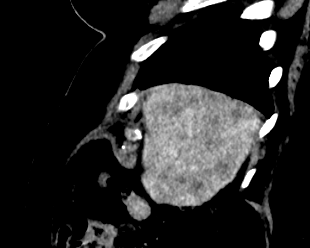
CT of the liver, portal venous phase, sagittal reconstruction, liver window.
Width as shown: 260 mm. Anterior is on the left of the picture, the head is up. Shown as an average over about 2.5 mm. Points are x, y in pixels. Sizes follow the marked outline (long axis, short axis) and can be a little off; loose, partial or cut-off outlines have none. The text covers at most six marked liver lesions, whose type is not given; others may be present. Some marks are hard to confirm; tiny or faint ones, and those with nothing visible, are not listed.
{"findings": "There are at least five marked areas on this plane; they are parts of at least four liver lesions. (1a) Lobulated slightly hypoattenuating part, in the right lobe, toward the back, at (212, 121). (2) Faintly hypoattenuating mass, in the right liver lobe, at (196, 186). (3) Slightly hypoattenuating lesion in the right lobe, at (176, 107). (1b) Hypoattenuating part in the right liver lobe, posteriorly, at (239, 112). (4) Hypoattenuating lesion, 17 by 13 mm, in the right lobe, posteriorly, at (222, 167).", "appearance": "Part 1a is hypoattenuating to the liver parenchyma by about 15 HU (75 versus 90 HU). It may consist of adjoining lesions.", "impression": "Multiple liver lesions in the right lobe. All are hypoattenuating to the liver."}